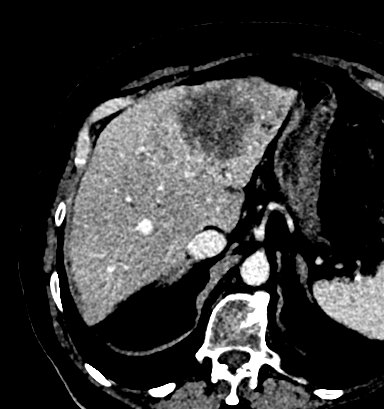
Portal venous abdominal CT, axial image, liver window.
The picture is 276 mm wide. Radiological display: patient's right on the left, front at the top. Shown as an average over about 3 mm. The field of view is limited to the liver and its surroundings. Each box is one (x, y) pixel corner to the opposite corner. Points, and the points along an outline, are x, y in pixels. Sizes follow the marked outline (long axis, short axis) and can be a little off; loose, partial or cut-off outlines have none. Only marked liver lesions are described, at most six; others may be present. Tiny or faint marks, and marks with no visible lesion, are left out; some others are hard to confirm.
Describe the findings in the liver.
Large hypoattenuating mass lesion in the left hepatic lobe, subcapsular.
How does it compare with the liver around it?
It measures about 60 HU against about 100 HU in the liver around it. It is partially enhancing, ranging from about 35 to 90 HU.
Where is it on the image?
It lies at (216, 119).